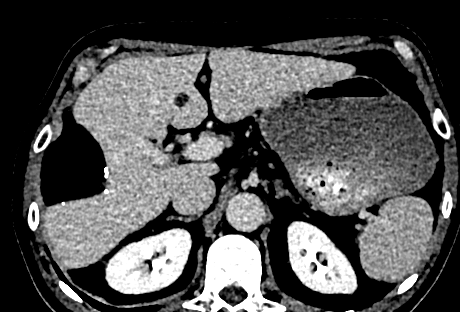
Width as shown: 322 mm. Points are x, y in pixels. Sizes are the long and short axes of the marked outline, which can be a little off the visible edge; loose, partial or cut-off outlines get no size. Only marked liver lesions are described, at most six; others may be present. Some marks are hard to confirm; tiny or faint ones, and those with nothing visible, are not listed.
Liver CT, axial image, liver window.
This slice shows a round hypoattenuating lesion in the liver, about 10 x 9 mm. It measures about 15 HU against about 105 HU in the liver around it. It is well defined. Location on the image: (181, 99).